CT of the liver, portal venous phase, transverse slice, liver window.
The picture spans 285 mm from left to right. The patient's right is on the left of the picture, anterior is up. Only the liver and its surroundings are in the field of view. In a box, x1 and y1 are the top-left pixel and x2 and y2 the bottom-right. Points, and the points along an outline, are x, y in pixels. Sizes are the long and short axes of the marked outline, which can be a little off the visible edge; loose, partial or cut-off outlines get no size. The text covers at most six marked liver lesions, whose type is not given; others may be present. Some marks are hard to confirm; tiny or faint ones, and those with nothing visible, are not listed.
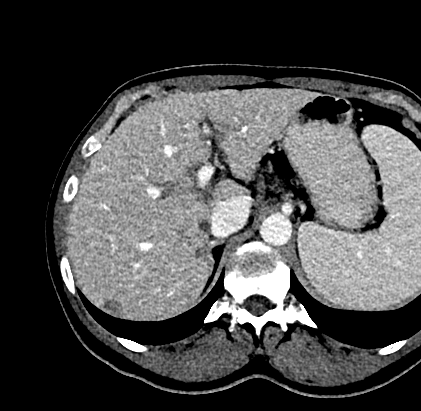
Description: Hypoattenuating lesion in the right lobe, toward the back, subcapsular, about 12 by 10 mm. It measures about 70 HU against about 105 HU in the liver around it. Its bounding box is x1=103 y1=300 x2=119 y2=313.
Conclusion: Hypoattenuating lesion in the right lobe, up to 1.2 cm here.